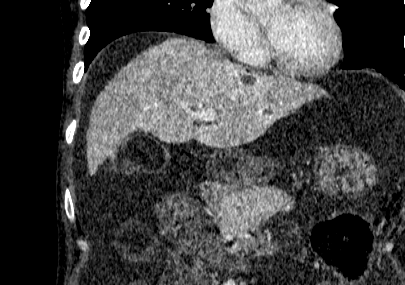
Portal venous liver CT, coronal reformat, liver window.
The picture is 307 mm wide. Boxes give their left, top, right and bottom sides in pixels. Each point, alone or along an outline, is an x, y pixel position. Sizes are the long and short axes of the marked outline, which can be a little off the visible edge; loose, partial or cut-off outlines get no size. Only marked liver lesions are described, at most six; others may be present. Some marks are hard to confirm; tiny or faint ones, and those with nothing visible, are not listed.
Two marked liver lesions are seen on this plane. (1) Round poorly enhancing, hypoattenuating lesion, 1.2 x 1.1 cm, in the left liver lobe, outline (246, 71) (249, 71) (254, 77) (254, 81) (251, 85) (244, 85) (241, 79) (241, 74) (245, 73). (2) Hypoattenuating lesion, in the left liver lobe, at (267, 112). This plane passes near its edge. Lesion 1 measures about 55 HU against about 120 HU in the liver around it. It is well circumscribed.